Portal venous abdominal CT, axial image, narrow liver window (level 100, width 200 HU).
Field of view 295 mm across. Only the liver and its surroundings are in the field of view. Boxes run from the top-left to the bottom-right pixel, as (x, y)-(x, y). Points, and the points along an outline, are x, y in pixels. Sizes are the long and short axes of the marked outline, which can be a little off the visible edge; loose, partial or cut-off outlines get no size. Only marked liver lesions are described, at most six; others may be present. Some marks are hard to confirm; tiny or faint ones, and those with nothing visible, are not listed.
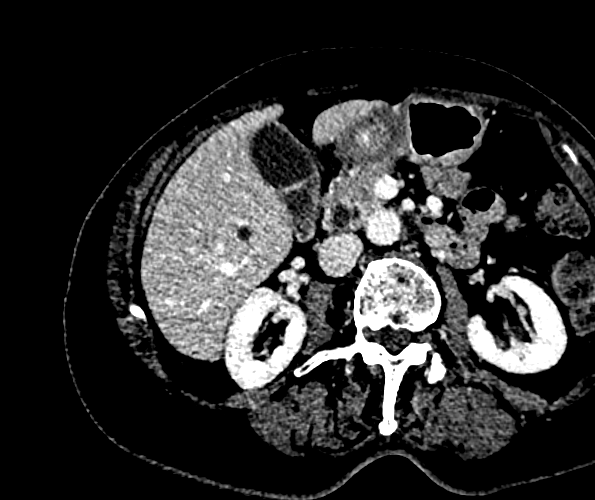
FINDINGS: There is a hypoattenuating focal lesion in the right liver lobe, measuring about 6 mm. At this size it is too small to characterize. Position: (238, 227)-(250, 239).
Conclusion: Hypoattenuating focal lesion, 6 mm, in the right liver lobe.